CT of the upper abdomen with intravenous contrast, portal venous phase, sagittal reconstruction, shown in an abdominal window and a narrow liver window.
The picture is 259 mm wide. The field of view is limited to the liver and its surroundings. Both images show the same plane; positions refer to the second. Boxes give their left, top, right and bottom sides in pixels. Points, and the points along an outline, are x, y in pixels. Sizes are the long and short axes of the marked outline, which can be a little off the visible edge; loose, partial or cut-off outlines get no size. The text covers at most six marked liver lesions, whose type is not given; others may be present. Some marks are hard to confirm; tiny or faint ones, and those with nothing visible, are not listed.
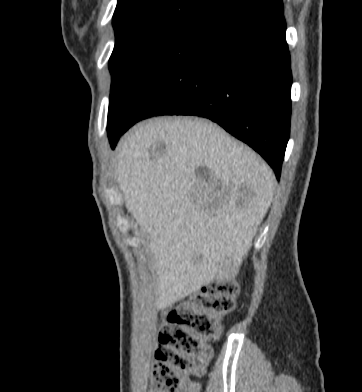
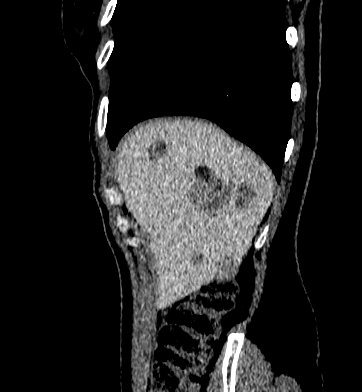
Description: Four marked liver lesions are seen on this plane. (1) Lobulated hypoattenuating mass, 47 by 34 mm overall, in the right lobe, outline (200, 165) (207, 165) (212, 167) (221, 179) (230, 181) (235, 186) (238, 184) (248, 183) (253, 190) (253, 194) (245, 207) (237, 207) (234, 199) (230, 198) (218, 210) (212, 212) (197, 210) (189, 200) (188, 190) (195, 178) (196, 167). (2) 16 by 13 mm poorly enhancing, hypoattenuating lesion in the right lobe, outline (158, 140) (165, 142) (165, 154) (162, 157) (152, 159) (149, 157) (148, 149) (153, 142). (3) Rounded hypoattenuating lesion, 12 by 12 mm, in the right lobe, toward the back, outline (227, 257) (231, 258) (234, 262) (234, 268) (229, 272) (224, 272) (220, 270) (218, 264) (222, 259). (4) Hypoattenuating lesion in the right lobe, at (196, 257). Only its margin lies in this plane. Lesion 1 is hypoattenuating to the liver parenchyma by about 30 HU (65 versus 95 HU). It enhances only in part, measuring from about 25 to 85 HU. It could be a cluster of lesions or two adjacent lesions that have merged.
IMPRESSION: Four liver lesions in the right lobe, the largest 4.7 cm on this plane. All are hypoattenuating to the liver.